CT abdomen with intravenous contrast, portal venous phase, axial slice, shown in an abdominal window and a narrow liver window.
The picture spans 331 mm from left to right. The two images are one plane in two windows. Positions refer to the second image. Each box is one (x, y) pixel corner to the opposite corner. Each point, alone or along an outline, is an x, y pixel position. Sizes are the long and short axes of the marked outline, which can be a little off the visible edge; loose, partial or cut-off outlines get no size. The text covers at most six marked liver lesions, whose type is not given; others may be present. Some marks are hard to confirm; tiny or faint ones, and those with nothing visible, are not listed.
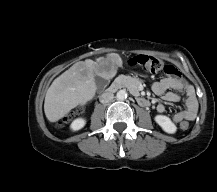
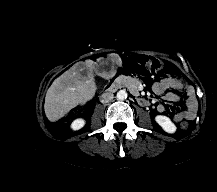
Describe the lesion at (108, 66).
Ovoid hypoattenuating mass in the liver. It is larger on the slices above. It is hypoattenuating to the liver parenchyma by about 40 HU (65 versus 105 HU).
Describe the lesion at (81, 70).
Round hypoattenuating focal lesion in the liver. It is larger on the slices above. Its attenuation is about 75 HU; the adjacent liver is about 95 HU.